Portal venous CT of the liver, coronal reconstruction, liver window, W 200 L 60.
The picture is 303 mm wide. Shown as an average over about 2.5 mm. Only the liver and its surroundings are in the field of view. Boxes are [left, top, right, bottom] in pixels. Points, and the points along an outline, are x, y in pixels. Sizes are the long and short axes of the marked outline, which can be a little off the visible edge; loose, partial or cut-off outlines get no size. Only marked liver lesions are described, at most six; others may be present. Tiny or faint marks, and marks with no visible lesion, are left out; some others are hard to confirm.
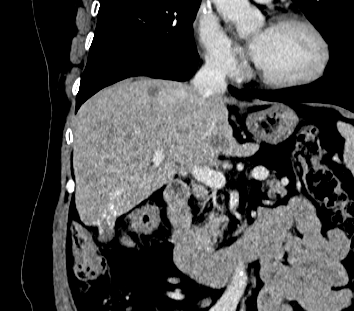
Description: At least three marked liver lesions are seen on this plane. (1) 1.4 x 1.2 cm hypoattenuating, poorly enhancing lesion in the liver, within [210, 134, 224, 147]. (2) Hypoattenuating, poorly enhancing lesion, in the right liver lobe, at (106, 227). (3) 0.9 cm hypoattenuating focal lesion in the liver, within [148, 87, 158, 96]. Lesion 1's attenuation is about 50 HU; the adjacent liver is about 80 HU.
Summary: Multiple liver lesions. All are hypoattenuating to the liver.